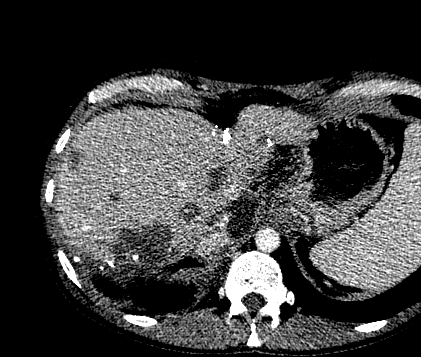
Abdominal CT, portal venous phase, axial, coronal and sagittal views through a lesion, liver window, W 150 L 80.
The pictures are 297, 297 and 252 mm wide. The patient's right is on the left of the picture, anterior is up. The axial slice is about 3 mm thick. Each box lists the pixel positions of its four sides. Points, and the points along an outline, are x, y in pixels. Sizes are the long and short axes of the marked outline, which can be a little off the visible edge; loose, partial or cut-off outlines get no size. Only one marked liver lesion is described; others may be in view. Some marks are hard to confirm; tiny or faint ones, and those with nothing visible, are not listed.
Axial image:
There is an ovoid poorly enhancing, hypoattenuating lesion in the liver, measuring about 44 x 29 mm. Its attenuation is about 40 HU; the adjacent liver is about 85 HU. Its edge follows (153, 225) (165, 226) (171, 232) (171, 239) (166, 250) (166, 255) (160, 262) (154, 265) (149, 265) (141, 261) (136, 256) (118, 257) (112, 252) (110, 246) (111, 242) (116, 233) (121, 228).
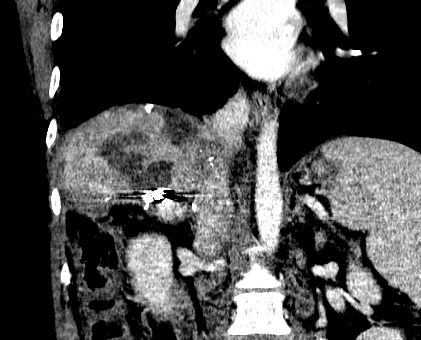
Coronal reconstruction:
56 x 37 mm overall. Its outline runs through (135, 128) (143, 130) (147, 136) (147, 142) (141, 148) (146, 161) (151, 163) (162, 160) (170, 163) (171, 176) (166, 186) (143, 190) (131, 189) (100, 154) (99, 146) (105, 140) (116, 135) (125, 135).
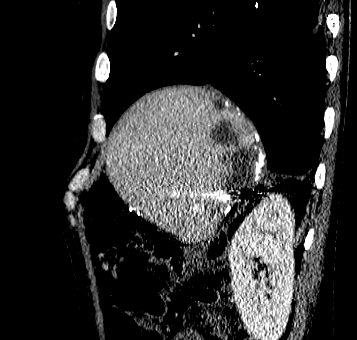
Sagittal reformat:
50 x 26 mm overall. Outline: (220, 121) (229, 122) (237, 133) (240, 144) (251, 146) (257, 152) (257, 176) (255, 181) (249, 186) (243, 186) (235, 190) (227, 190) (223, 186) (227, 167) (222, 161) (222, 157) (229, 149) (223, 145) (215, 144) (210, 135) (211, 130).
IMPRESSION: The lesion has a longest axial diameter of 45 mm over all slices, spans 50 mm from top to bottom and holds about 26 mL.